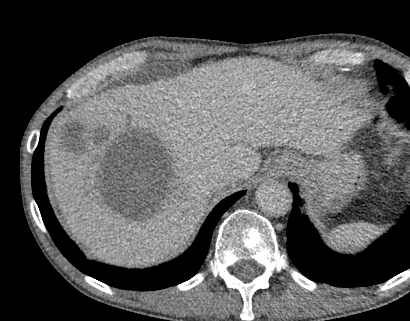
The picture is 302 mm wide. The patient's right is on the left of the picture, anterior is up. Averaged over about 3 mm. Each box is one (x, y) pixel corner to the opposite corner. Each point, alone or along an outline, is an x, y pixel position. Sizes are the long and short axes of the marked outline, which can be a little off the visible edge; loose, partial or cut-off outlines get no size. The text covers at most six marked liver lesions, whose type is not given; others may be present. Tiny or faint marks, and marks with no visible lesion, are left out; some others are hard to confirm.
Abdominal CT, axial slice, soft-tissue window, W 350 L 50.
FINDINGS: A large hypoattenuating lesion is seen mainly in the right lobe. It is hypoattenuating to the liver parenchyma by about 55 HU (30 versus 85 HU). Its outline is notched, as when neighboring lesions touch. Position: (136, 178).
Conclusion: Large hypoattenuating lesion mainly in the right lobe on this slice.